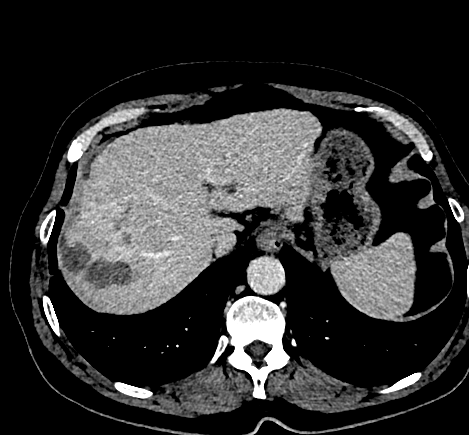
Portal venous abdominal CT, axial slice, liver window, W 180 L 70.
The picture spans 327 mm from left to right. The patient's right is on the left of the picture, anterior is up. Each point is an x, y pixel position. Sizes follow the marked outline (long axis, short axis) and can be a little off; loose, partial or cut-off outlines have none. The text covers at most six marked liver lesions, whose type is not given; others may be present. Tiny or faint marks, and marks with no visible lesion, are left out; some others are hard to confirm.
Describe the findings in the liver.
This slice shows at least two marked liver lesions. (1) Lobulated hypoattenuating, poorly enhancing mass in the right liver lobe, 5.3 x 2.2 cm overall, at (76, 258). (2) 0.5 cm hypoattenuating lesion in the right hepatic lobe, at (127, 239). At this size, lesion 2 is too small to characterize.
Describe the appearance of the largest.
Lesion 1 measures about 40 HU against about 90 HU in the liver around it. It may consist of adjoining lesions.